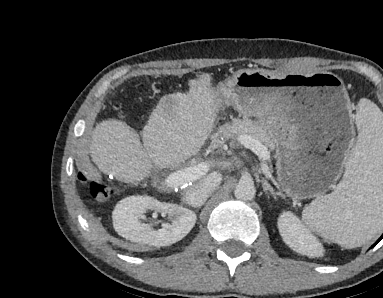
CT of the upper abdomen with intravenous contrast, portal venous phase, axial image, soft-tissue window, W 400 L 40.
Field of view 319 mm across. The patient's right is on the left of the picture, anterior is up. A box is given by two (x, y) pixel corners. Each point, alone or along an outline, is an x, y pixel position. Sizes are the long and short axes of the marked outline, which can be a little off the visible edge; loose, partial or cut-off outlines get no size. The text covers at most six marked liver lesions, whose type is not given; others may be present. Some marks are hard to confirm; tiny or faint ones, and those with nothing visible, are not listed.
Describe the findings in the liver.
There is an oval hypoattenuating lesion in the liver, measuring about 19 x 14 mm.
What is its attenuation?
Its attenuation is about 70 HU; the adjacent liver is about 100 HU.
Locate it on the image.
Outline: (167, 97) (172, 97) (177, 102) (176, 114) (173, 118) (164, 117) (160, 106) (162, 100).